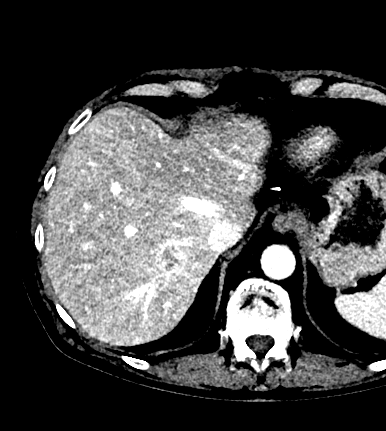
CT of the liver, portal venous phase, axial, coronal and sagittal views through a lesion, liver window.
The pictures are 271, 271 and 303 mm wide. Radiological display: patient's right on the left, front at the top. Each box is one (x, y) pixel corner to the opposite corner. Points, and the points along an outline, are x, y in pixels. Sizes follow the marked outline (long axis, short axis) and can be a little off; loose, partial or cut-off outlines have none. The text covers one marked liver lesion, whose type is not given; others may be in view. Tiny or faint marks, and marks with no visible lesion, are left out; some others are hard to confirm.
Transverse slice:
There is a lesion in the right lobe. Location on the image: (169, 258).
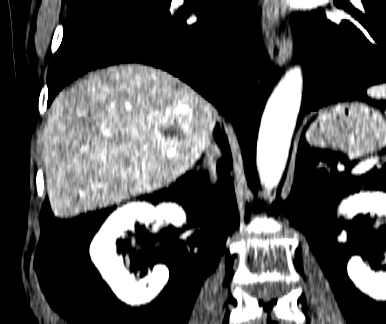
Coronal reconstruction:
Location on the image: (170, 129).
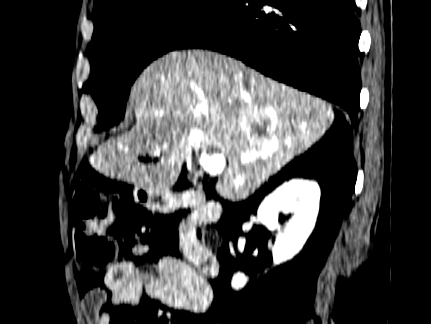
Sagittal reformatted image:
15 by 14 mm. Its outline runs through 254,119 267,119 267,133 263,138 254,136 254,134 251,133 250,125.
IMPRESSION: Lesion in the right lobe.